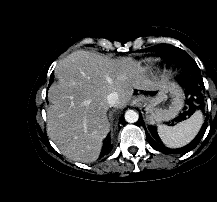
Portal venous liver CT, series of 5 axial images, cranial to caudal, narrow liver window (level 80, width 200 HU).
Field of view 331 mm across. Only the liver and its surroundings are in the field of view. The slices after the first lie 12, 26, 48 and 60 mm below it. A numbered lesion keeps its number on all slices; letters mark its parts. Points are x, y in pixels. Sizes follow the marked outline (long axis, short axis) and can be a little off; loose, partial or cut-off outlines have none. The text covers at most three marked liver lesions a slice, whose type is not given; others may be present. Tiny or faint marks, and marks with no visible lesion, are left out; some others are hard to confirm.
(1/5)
(1) There is a hypoattenuating lesion in the left liver lobe. Its attenuation is about 30 HU; the adjacent liver is about 75 HU. Position: (142, 64).
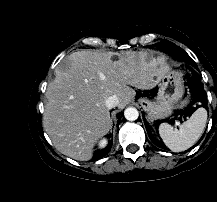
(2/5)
At least four marked liver lesions are seen on this slice. (2) Hypoattenuating focal lesion, in the right hepatic lobe, toward the front, at (65, 65). It is larger on the slices below. (3) Ovoid hypoattenuating lesion, 24 x 14 mm, in the left liver lobe, at (148, 57). (4) Hypoattenuating focal lesion in the left liver lobe, at (114, 58). This slice passes near its upper end. Lesion 2's attenuation is about 70 HU; the adjacent liver is about 90 HU.
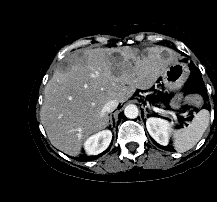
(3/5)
Three marked liver lesions are seen on this slice. (4) Large hypoattenuating lesion mostly in the left hepatic lobe, at (118, 65). (2) Hypoattenuating mass lesion mainly in the right lobe, at (79, 59). (5) Round hypoattenuating lesion, 17 x 15 mm, in the left liver lobe, at (165, 54). Lesion 4 is hypoattenuating to the liver parenchyma by about 20 HU (70 versus 90 HU). It could be a cluster of lesions or two adjacent lesions that have merged.
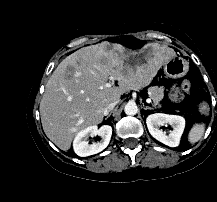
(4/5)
Two focal liver lesions are marked on this slice. (4) Large hypoattenuating lesion mainly in the left lobe, subcapsular, at (129, 60). (2) Ovoid hypoattenuating lesion, in the right lobe, toward the front, at (70, 70). It is larger on the slices above. Lesion 4's attenuation is about 65 HU; the adjacent liver is about 95 HU. It could be a cluster of lesions or two adjacent lesions that have merged.
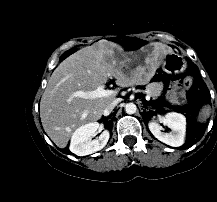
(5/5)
(4) There is a large hypoattenuating, poorly enhancing lesion mainly in the left lobe. Its attenuation is about 60 HU; the adjacent liver is about 90 HU. It could be a cluster of lesions or two adjacent lesions that have merged. Position: (126, 63).
Summary: These slices show six marked liver lesions in both lobes.